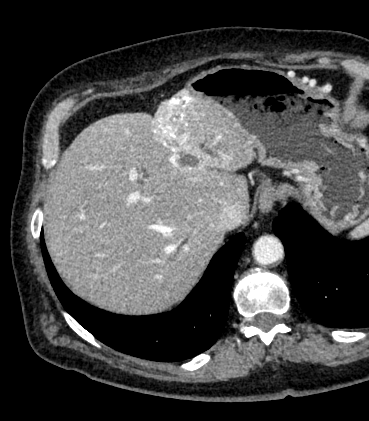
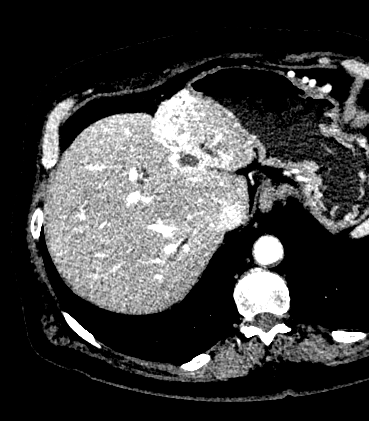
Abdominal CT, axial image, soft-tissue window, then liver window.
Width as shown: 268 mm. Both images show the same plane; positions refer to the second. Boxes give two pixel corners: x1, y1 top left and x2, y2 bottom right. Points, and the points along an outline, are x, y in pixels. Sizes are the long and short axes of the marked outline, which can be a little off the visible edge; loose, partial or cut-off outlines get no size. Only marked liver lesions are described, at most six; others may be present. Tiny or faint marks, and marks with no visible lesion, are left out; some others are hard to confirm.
Description: This slice shows a hypoattenuating lesion in the liver, about 1.4 x 1.0 cm. It is well defined. It lies within x1=178 y1=153 x2=197 y2=165.
IMPRESSION: Hypoattenuating lesion, 1.4 cm, in the liver.